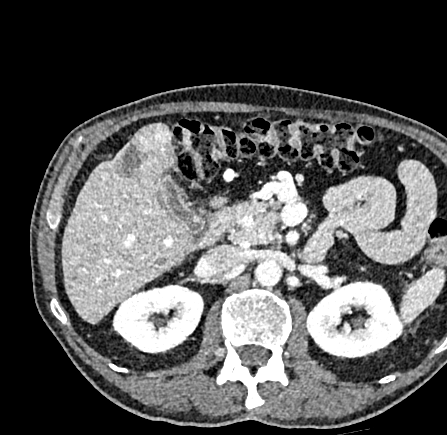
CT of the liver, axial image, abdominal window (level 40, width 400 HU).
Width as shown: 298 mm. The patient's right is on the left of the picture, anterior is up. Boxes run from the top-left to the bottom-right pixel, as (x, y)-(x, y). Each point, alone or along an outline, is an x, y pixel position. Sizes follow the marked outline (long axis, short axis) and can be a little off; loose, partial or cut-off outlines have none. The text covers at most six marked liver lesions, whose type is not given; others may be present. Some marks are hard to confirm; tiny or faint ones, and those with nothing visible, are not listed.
{"findings": "This slice shows an oval hypoattenuating lesion mostly in the right hepatic lobe, about 2.4 x 1.5 cm.", "appearance": "Its attenuation is about 50 HU; the adjacent liver is about 140 HU.", "position": "Its edge follows (131, 145) (135, 145) (140, 149) (144, 153) (144, 157) (136, 174) (130, 178) (123, 178) (117, 173) (116, 165) (121, 154).", "impression": "Oval hypoattenuating lesion mostly in the right hepatic lobe, up to 2.4 cm here."}